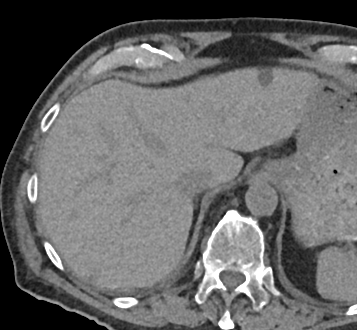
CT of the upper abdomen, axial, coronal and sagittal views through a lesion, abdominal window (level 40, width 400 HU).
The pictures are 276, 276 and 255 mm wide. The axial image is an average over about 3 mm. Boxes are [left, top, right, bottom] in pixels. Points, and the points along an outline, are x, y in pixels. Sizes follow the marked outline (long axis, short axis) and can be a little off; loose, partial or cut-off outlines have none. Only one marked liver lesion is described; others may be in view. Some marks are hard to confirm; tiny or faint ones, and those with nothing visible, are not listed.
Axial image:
A round hypoattenuating lesion is seen in the left hepatic lobe, subcapsular; it measures about 13 x 12 mm on this slice. It is hypoattenuating to the liver parenchyma by about 60 HU (5 versus 65 HU). Its margin is well defined. Its outline runs through 263,70 270,72 272,75 271,82 266,86 262,86 258,80 258,74.
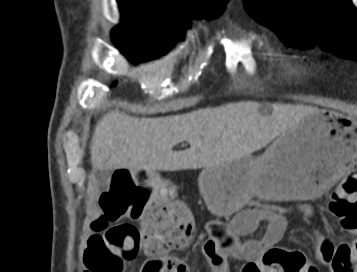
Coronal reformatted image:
12 x 11 mm. Outline: 260,103 269,103 272,107 271,114 260,114 258,111.
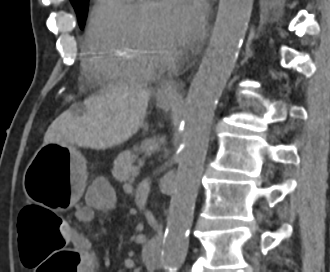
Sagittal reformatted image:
13 x 11 mm. Its edge follows 79,102 84,103 86,106 86,111 82,115 74,115 70,111 71,106 74,103.
IMPRESSION: The lesion spans 12 mm transverse, 13 mm anteroposterior and 11 mm craniocaudal, volume about 0.89 mL.